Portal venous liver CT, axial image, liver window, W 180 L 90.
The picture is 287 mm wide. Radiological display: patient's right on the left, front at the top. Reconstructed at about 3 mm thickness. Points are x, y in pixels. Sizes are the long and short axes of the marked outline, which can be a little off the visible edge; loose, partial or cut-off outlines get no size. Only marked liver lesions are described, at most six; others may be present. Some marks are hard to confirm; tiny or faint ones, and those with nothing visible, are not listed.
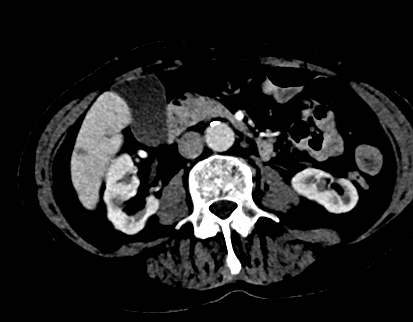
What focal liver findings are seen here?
There is a hypoattenuating lesion in the right hepatic lobe, measuring about 8 by 6 mm. At this size it is too small to characterize.
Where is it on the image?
It lies at (80, 151).